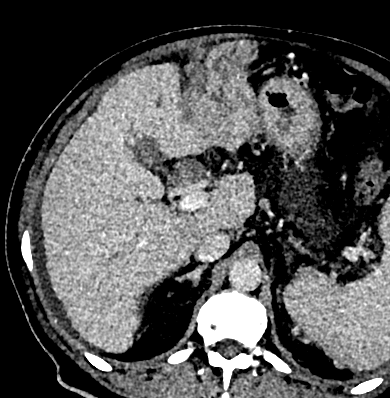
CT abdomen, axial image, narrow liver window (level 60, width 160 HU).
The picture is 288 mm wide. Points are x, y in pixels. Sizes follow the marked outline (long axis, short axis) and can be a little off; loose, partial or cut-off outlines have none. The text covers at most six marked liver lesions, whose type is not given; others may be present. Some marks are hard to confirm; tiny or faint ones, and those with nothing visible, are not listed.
This slice shows two marked liver lesions. (1) Large mildly hypoattenuating mass lesion in the left liver lobe, at (208, 107). (2) 7 mm hypoattenuating focal lesion in the left liver lobe, at (159, 102). Lesion 1 measures about 65 HU against about 80 HU in the liver around it. It may consist of adjoining lesions.